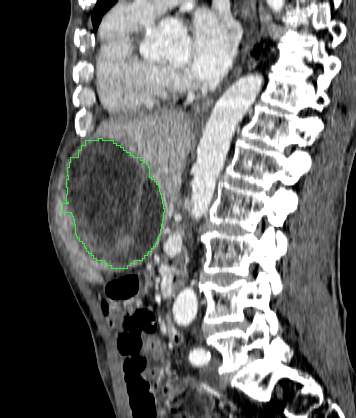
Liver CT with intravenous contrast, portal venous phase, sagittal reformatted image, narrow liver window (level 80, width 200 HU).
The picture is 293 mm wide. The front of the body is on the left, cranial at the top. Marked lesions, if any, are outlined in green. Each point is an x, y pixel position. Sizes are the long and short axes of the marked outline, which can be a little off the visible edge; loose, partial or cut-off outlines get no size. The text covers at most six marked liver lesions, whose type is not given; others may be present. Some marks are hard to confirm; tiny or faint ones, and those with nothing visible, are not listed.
Findings: Hypoattenuating lesion in the left hepatic lobe, about 109 by 81 mm. Its attenuation is about 30 HU; the adjacent liver is about 85 HU.
IMPRESSION: Hypoattenuating lesion in the left hepatic lobe, 10.9 cm on this plane.